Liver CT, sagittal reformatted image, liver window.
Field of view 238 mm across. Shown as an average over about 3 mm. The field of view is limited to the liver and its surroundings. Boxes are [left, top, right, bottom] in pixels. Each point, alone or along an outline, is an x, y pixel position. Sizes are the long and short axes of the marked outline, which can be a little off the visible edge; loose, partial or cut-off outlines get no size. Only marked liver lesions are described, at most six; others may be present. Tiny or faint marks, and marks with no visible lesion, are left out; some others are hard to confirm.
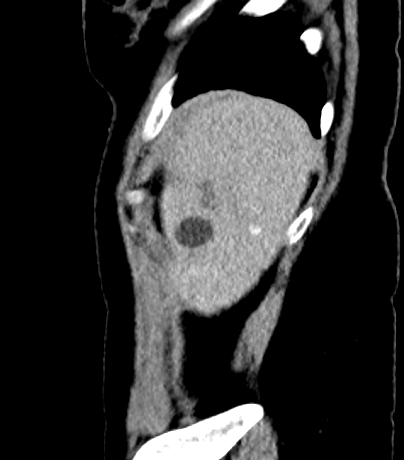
Findings: Two marked liver lesions are seen on this plane. (1) Hypoattenuating lesion, in the right liver lobe, at (194, 231). Only its margin lies in this plane. (2) Hypoattenuating focal lesion in the right lobe, at (210, 197). Lesion 1's attenuation is about 10 HU; the adjacent liver is about 75 HU. It is well circumscribed.
Summary: Multiple liver lesions in the right lobe.